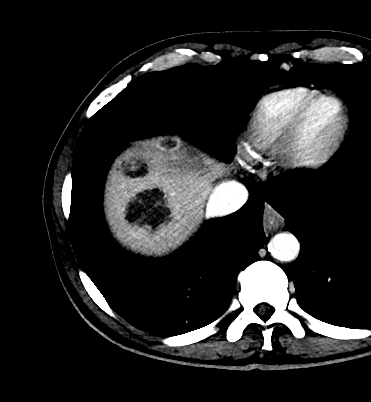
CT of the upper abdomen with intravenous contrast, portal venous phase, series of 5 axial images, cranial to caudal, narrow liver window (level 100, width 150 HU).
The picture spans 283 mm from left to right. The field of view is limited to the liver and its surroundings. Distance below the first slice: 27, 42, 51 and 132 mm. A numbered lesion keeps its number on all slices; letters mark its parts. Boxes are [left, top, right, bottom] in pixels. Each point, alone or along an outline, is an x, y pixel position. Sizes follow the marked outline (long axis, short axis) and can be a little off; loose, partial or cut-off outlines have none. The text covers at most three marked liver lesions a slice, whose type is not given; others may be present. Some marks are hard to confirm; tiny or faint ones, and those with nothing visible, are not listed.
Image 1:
There are three marked areas on this slice; they are parts of two liver lesions. (1) Rounded hypoattenuating lesion, 35 x 32 mm, in the right liver lobe, within [125, 188, 170, 230]. (2a) Lobulated hypoattenuating part in the right liver lobe, at (134, 166). This slice passes near its upper end. (2b) Rounded poorly enhancing, hypoattenuating part in the liver, subcapsular, at (168, 142). This slice passes near its upper end. Lesion 1 measures about 40 HU against about 120 HU in the liver around it. It is well defined.
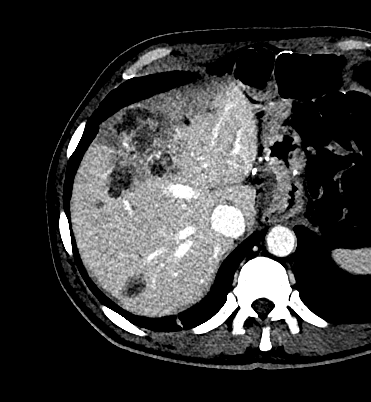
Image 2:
Three focal liver lesions are marked on this slice. (2) 76 x 57 mm hypoattenuating lesion mostly in the right hepatic lobe, within [105, 108, 174, 197]. (3) 19 x 15 mm hypoattenuating focal lesion in the right liver lobe, posteriorly, within [123, 275, 145, 296]. (4) 6 mm hypoattenuating lesion in the right lobe, within [96, 201, 103, 207]. Lesion 4 is too small to characterize. Lesion 2 is hypoattenuating to the liver parenchyma by about 45 HU (75 versus 120 HU). It enhances unevenly, from about 40 to 115 HU.
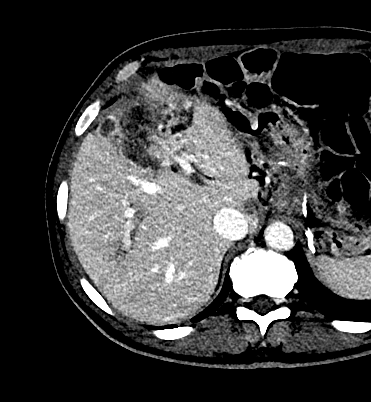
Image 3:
Three focal liver lesions are marked on this slice. (2) Large lobulated hypoattenuating mass lesion, mostly in the right hepatic lobe, at (142, 133). (5) Rounded hypoattenuating lesion, in the right hepatic lobe, at (120, 253). It is larger on the slices below. (6) Hypoattenuating lesion, 7 mm, in the liver, within [246, 202, 254, 209]. Lesion 2 is hypoattenuating to the liver parenchyma by about 50 HU (65 versus 115 HU). It enhances only in part, measuring from about 35 to 120 HU.
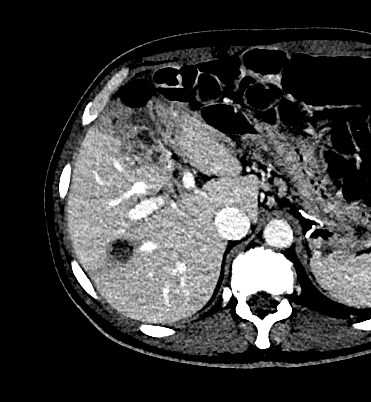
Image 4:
Two marked liver lesions are seen on this slice. (2) Hypoattenuating mass mostly in the right hepatic lobe, at (142, 133). (5) 22 x 19 mm rounded hypoattenuating focal lesion in the right hepatic lobe, within [107, 239, 133, 263]. Lesion 2's attenuation is about 85 HU; the adjacent liver is about 110 HU. It shows heterogeneous contrast enhancement, from about 45 to 110 HU.
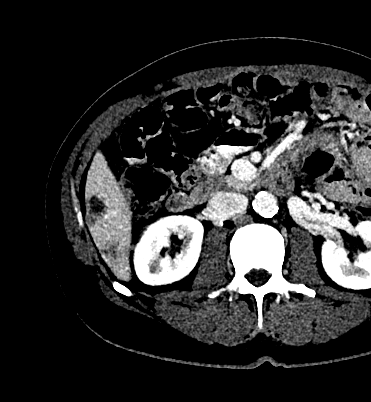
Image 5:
This slice shows two marked liver lesions. (7) Hypoattenuating, poorly enhancing focal lesion, 18 x 15 mm, in the right liver lobe, within [87, 196, 105, 219]. (8) Hypoattenuating lesion, in the right liver lobe, at (113, 249). Lesion 7's attenuation is about 45 HU; the adjacent liver is about 125 HU.
Impression: Eight marked liver lesions are seen on these slices.